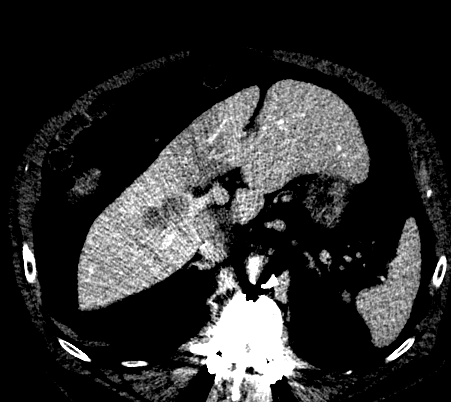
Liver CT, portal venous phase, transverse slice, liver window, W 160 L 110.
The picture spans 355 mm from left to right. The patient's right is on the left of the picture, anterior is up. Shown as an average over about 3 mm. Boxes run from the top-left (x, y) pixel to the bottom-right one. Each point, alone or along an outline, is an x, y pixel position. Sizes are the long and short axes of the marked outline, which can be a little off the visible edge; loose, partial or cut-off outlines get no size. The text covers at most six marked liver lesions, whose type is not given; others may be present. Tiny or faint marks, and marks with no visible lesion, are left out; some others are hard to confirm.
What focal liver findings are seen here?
There is a hypoattenuating mass in the liver. This slice passes near its lower end.
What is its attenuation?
It is hypoattenuating to the liver parenchyma by about 50 HU (90 versus 140 HU).
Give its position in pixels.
Position: (154, 217).